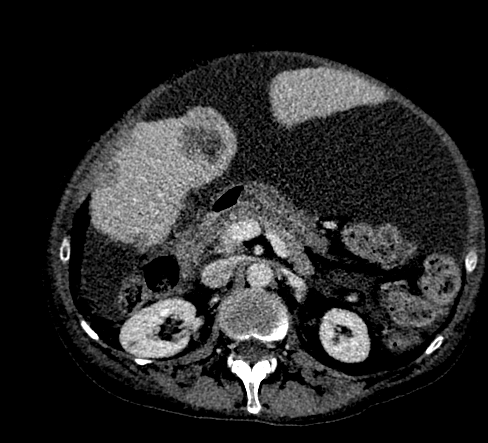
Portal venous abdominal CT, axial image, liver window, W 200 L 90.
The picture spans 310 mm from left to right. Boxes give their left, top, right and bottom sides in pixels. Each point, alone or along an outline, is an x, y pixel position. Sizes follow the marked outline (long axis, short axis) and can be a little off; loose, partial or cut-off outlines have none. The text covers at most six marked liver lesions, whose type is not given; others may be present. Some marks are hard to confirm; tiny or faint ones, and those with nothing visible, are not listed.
FINDINGS: Three marked liver lesions are seen on this slice. (1) Hypoattenuating lesion mainly in the left lobe, at (199, 143). This slice passes near its lower end. (2) Hypoattenuating lesion, 1.4 x 1.4 cm, in the right liver lobe, within left=99, top=163, right=118, bottom=184. (3) Hypoattenuating lesion, in the right hepatic lobe, at (138, 240). Lesion 1 is hypoattenuating to the liver parenchyma by about 45 HU (60 versus 105 HU). It is partially enhancing, ranging from about 30 to 90 HU.
Summary: Multiple liver lesions in both lobes. All are hypoattenuating to the liver.